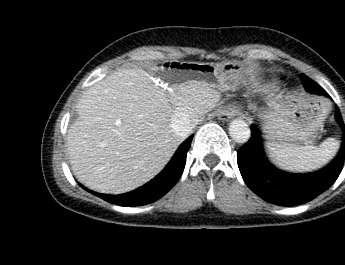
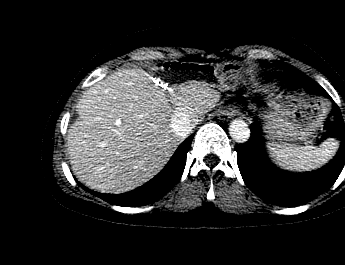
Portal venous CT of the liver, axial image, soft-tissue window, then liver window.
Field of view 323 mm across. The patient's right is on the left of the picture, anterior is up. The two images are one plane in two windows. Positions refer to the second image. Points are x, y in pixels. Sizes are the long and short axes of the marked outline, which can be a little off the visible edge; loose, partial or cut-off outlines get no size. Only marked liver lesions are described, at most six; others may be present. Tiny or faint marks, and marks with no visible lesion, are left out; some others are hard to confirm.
Description: A poorly enhancing, hypoattenuating lesion is seen in the right hepatic lobe. It is hypoattenuating to the liver parenchyma by about 75 HU (55 versus 130 HU). It is well circumscribed. It lies at (74, 115).
IMPRESSION: Poorly enhancing, hypoattenuating lesion in the right hepatic lobe.